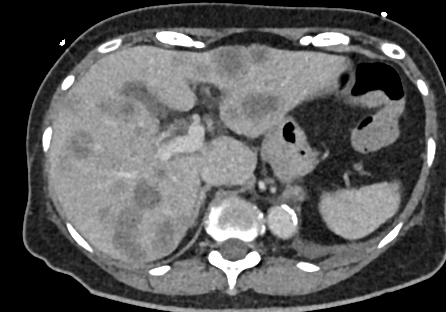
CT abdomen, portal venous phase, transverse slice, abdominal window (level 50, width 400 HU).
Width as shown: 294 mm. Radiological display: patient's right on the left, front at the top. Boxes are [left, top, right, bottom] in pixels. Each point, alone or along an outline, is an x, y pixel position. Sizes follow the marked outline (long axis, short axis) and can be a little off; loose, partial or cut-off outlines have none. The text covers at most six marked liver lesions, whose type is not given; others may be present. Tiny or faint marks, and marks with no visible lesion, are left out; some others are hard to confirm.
On this image: This slice shows ten marked areas, which belong to eight liver lesions. (1a) Lobulated hypoattenuating part in the right hepatic lobe, toward the back, at (124, 219). (2) Hypoattenuating lesion, in the right liver lobe, at (81, 146). (3) Ovoid hypoattenuating mass lesion, 37 x 23 mm, in the left lobe, within [212, 46, 267, 79]. (4) Ovoid hypoattenuating lesion, 38 x 21 mm, in the liver, within [225, 92, 281, 122]. (1b) Hypoattenuating part mainly in the right lobe, at (167, 233). (5a) 28 x 17 mm hypoattenuating part mainly in the right lobe, within [97, 97, 138, 121]. Part 1a is hypoattenuating to the liver parenchyma by about 40 HU (60 versus 100 HU). It enhances only in part, measuring from about 30 to 100 HU. It may consist of adjoining lesions.
Impression: Multiple liver lesions in both lobes. All are hypoattenuating to the liver.